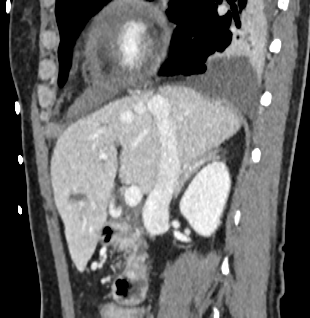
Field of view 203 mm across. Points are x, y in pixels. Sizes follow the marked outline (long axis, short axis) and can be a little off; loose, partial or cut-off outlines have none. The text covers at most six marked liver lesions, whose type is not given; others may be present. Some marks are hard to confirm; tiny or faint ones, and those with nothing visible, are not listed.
Abdominal CT, sagittal reformatted image, soft-tissue window.
- Findings: This plane shows an oval hypoattenuating lesion in the liver, about 10 by 6 mm.
- Appearance: It is hypoattenuating to the liver parenchyma by about 100 HU (35 versus 135 HU). It is well defined.
- Position: (76, 197).
- Impression: Oval hypoattenuating lesion, 1.0 cm, in the liver.